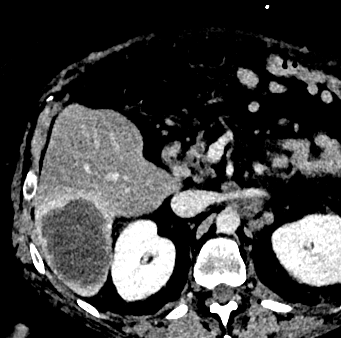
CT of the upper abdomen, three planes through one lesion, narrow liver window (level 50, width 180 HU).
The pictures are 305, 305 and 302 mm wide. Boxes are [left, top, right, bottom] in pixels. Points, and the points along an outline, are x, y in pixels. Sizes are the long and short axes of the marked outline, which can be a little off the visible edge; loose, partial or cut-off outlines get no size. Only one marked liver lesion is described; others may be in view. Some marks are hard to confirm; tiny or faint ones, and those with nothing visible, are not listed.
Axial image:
This slice shows an ovoid hypoattenuating focal lesion in the right liver lobe, about 77 by 58 mm. It measures about 20 HU against about 75 HU in the liver around it. Outline: 75,200 84,200 91,203 101,213 105,221 104,228 111,260 102,279 93,284 81,285 65,279 58,273 48,252 46,239 42,234 43,217 50,211 60,209 69,202.
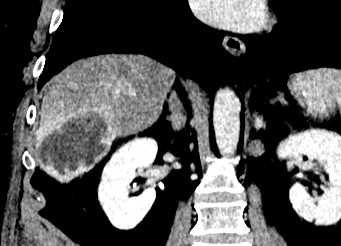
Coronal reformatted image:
68 by 45 mm. Its edge follows 90,113 94,113 102,117 106,125 106,134 104,139 105,149 93,163 89,166 80,167 74,171 60,173 51,164 42,162 39,157 39,148 47,136 52,132 59,130 61,126 71,118.
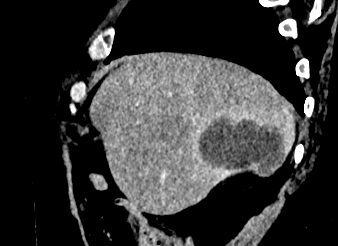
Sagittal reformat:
76 by 46 mm. Its outline runs through 221,116 228,117 235,123 242,120 250,120 260,126 267,125 275,127 282,136 283,144 283,156 277,166 268,173 260,173 254,169 227,170 223,167 213,166 204,159 200,149 201,136 208,127.
IMPRESSION: The lesion has a longest axial diameter of 78 mm over all slices, spans 56 mm from top to bottom and holds about 120 mL.